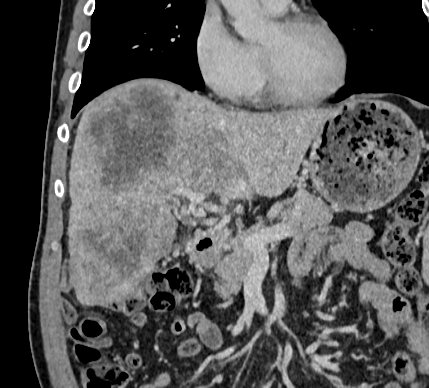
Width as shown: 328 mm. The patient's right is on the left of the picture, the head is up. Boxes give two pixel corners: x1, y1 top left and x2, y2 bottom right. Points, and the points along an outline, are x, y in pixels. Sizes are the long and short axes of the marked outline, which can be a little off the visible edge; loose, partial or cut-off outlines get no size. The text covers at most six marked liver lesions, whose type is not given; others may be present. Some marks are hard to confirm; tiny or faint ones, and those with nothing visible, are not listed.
CT of the liver, portal venous phase, coronal reconstruction, abdominal window (level 50, width 350 HU).
This plane shows two marked areas that join into one lesion outside it. (1a) Large lobulated hypoattenuating part mainly in the right lobe, at (136, 137). (1b) Large hypoattenuating part in the right hepatic lobe, at (117, 246). Part 1a measures about 40 HU against about 90 HU in the liver around it. It is partially enhancing, ranging from about 10 to 85 HU. Its outline is notched, as when neighboring lesions touch.